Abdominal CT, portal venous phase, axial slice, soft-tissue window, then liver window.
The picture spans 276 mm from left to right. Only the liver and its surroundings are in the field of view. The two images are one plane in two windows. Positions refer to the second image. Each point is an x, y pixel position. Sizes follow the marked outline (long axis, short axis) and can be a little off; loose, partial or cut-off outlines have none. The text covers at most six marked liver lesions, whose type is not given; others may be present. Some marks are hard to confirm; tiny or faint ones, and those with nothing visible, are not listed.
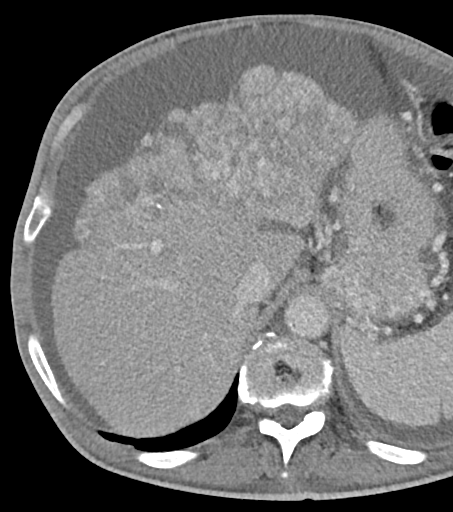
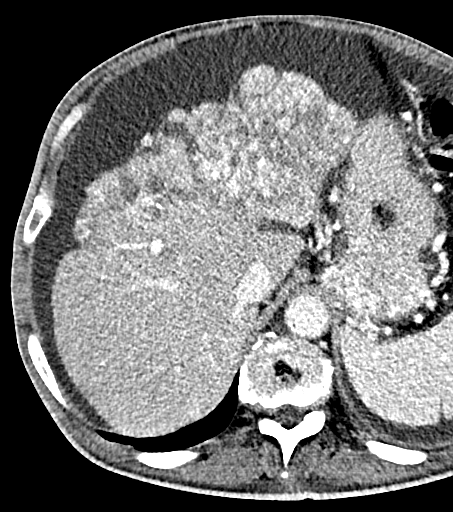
Findings: A large lobulated mass lesion with heterogeneous contrast enhancement is seen mainly in the left lobe. It ranges from about 45 to 110 HU. It could be a cluster of lesions or two adjacent lesions that have merged. It lies at (281, 122).
Conclusion: Large lobulated mass lesion with heterogeneous contrast enhancement mainly in the left lobe on this slice.